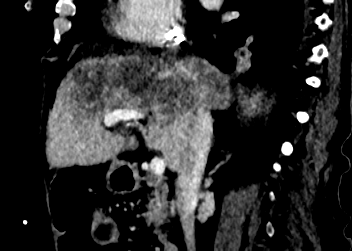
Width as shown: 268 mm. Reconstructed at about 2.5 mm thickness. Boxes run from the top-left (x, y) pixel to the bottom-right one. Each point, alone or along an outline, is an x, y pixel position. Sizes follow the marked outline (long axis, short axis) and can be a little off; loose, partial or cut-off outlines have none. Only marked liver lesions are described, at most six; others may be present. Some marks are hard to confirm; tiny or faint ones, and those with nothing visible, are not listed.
CT of the upper abdomen, portal venous phase, sagittal reformat, liver window, W 180 L 100.
On this image: There is a large lobulated hypoattenuating lesion in the liver. It measures about 65 HU against about 110 HU in the liver around it. It is partially enhancing, ranging from about 35 to 95 HU. It could be a cluster of lesions or two adjacent lesions that have merged. It lies at (138, 80).
Impression: Large lobulated hypoattenuating lesion in the liver.